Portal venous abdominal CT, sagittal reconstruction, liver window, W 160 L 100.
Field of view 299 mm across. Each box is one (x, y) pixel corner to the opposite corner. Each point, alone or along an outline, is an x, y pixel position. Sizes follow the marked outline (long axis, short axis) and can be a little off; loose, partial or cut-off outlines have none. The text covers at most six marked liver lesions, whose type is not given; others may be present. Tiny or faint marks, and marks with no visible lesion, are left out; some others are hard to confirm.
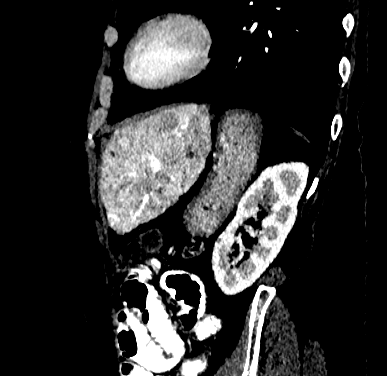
This plane shows three marked areas that join into one lesion outside it. (1a) Heterogeneously enhancing part in the left lobe, at (166, 122). (1b) Hypoattenuating part in the left lobe, at (146, 185). (1c) Hypoattenuating part, in the left hepatic lobe, at (159, 190). Part 1a's outline is notched, as when neighboring lesions touch.